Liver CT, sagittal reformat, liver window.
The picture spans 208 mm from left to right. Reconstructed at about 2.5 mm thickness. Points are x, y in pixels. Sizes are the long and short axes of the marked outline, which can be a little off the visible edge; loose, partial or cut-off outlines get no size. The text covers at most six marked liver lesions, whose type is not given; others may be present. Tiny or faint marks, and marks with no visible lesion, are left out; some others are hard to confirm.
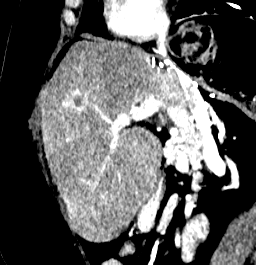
FINDINGS: This plane shows a faintly hypoattenuating lesion in the liver. Its attenuation is about 70 HU; the adjacent liver is about 85 HU. Position: (77, 100).
Conclusion: Faintly hypoattenuating lesion in the liver on this plane.